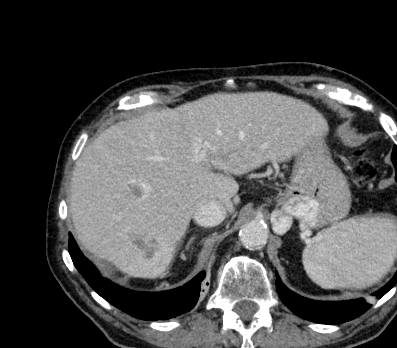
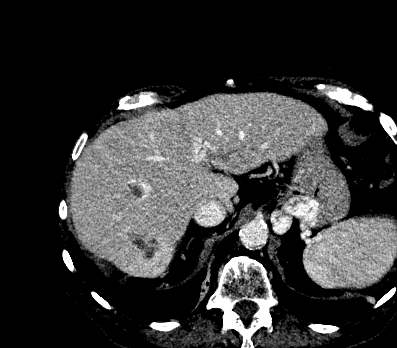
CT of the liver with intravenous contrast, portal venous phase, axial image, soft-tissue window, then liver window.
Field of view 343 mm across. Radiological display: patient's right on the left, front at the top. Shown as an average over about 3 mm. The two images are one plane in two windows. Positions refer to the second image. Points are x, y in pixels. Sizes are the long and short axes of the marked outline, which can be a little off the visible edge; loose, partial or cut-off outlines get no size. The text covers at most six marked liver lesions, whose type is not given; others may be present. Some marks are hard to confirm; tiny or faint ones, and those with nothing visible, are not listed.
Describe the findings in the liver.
A hypoattenuating lesion is seen in the right lobe, toward the back. It is larger on the slices above.
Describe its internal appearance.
It measures about 75 HU against about 120 HU in the liver around it.
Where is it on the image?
Location on the image: (148, 247).